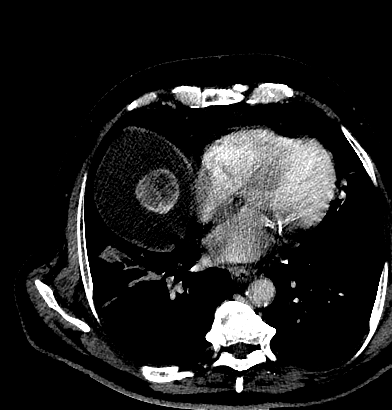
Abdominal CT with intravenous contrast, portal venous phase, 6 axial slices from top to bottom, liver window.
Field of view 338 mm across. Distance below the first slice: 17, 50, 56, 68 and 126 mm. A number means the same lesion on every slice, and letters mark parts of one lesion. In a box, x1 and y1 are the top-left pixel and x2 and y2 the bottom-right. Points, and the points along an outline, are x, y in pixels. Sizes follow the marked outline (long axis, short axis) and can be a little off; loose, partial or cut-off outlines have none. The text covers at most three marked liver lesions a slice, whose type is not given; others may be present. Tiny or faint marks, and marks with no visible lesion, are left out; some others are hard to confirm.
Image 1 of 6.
(1) Poorly enhancing, hypoattenuating mass lesion in the liver, about 34 x 31 mm. It measures about 45 HU against about 85 HU in the liver around it. Its bounding box is x1=139 y1=171 x2=176 y2=207.
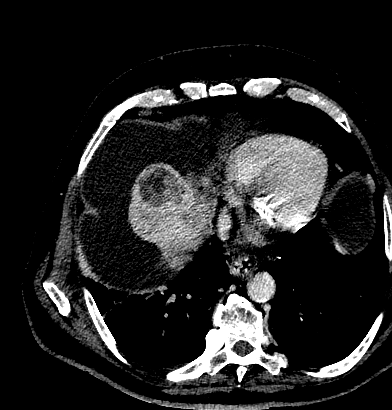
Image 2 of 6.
This slice shows two marked liver lesions. (1) 38 x 34 mm round poorly enhancing, hypoattenuating mass in the liver, within x1=139 y1=168 x2=180 y2=205. (2) Hypoattenuating lesion in the liver, at (185, 216). Lesion 1 is hypoattenuating to the liver parenchyma by about 40 HU (50 versus 90 HU).
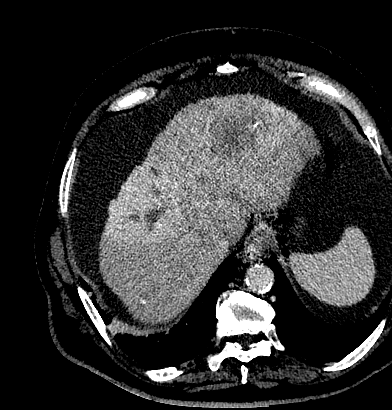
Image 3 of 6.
This slice shows at least two marked liver lesions. (3) Hypoattenuating lesion, in the left liver lobe, at (232, 135). (4) Poorly enhancing, hypoattenuating focal lesion, in the right hepatic lobe, at (151, 217). Lesion 3 measures about 70 HU against about 90 HU in the liver around it.
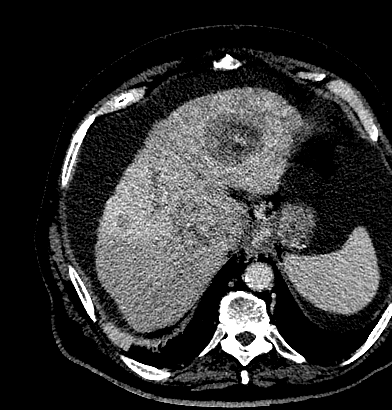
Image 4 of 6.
This slice shows three marked liver lesions. (3) Large hypoattenuating mass, in the left lobe, at (231, 138). (5) Slightly hypoattenuating lesion in the liver, at (184, 225). (6) 14 x 12 mm faintly hypoattenuating focal lesion in the right lobe, within x1=117 y1=214 x2=132 y2=227. Lesion 3 is hypoattenuating to the liver parenchyma by about 30 HU (60 versus 90 HU).
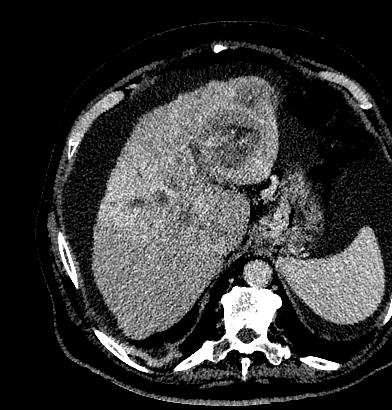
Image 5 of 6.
This slice shows three marked liver lesions. (3) Large hypoattenuating lesion in the left lobe, at (232, 139). (5) Lesion in the liver, at (182, 220). (7) Hypoattenuating lesion in the right hepatic lobe, at (160, 201). Lesion 3 measures about 65 HU against about 85 HU in the liver around it.
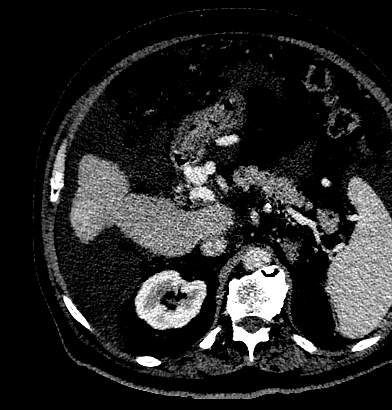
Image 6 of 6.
(8) Slightly hyperattenuating lesion in the right liver lobe. It measures about 95 HU against about 80 HU in the liver around it. Location on the image: (84, 219).
IMPRESSION: These slices show eight marked liver lesions in both lobes.